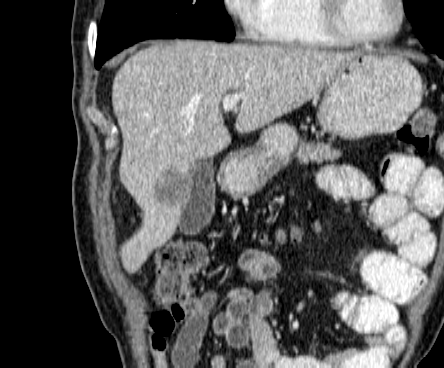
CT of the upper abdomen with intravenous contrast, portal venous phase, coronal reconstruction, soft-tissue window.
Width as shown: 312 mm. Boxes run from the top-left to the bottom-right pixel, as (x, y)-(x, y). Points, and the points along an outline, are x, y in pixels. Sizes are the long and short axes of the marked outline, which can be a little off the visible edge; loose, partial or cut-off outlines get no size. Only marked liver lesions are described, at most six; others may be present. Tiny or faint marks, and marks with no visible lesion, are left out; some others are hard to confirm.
There is a rounded poorly enhancing, hypoattenuating lesion in the liver, measuring about 28 x 25 mm. It measures about 55 HU against about 120 HU in the liver around it. Position: (154, 167)-(189, 205).